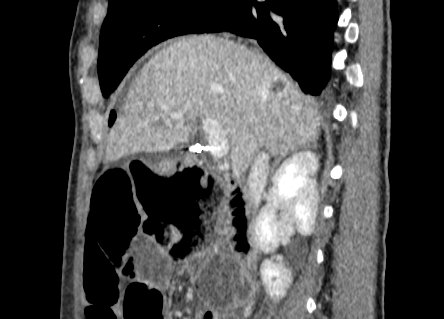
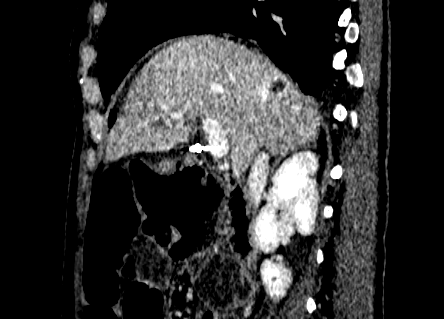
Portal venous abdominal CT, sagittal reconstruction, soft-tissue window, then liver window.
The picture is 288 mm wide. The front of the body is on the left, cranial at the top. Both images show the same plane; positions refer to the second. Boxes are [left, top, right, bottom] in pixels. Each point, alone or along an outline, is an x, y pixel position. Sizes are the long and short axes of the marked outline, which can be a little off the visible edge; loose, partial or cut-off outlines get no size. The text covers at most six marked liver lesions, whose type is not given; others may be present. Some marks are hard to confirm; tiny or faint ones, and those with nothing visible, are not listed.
- Findings: This plane shows a hypoattenuating focal lesion in the liver, about 10 x 8 mm.
- Appearance: It measures about 40 HU against about 120 HU in the liver around it. Its margin is well defined.
- Position: [270, 80, 283, 93].
- Impression: Hypoattenuating focal lesion in the liver, 1.0 cm on this plane.